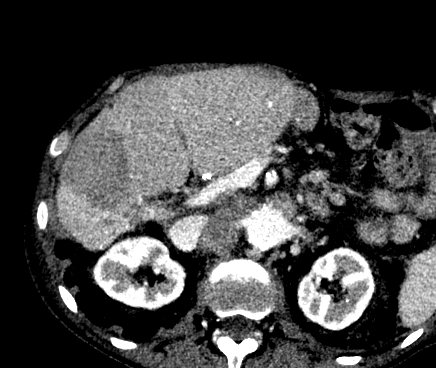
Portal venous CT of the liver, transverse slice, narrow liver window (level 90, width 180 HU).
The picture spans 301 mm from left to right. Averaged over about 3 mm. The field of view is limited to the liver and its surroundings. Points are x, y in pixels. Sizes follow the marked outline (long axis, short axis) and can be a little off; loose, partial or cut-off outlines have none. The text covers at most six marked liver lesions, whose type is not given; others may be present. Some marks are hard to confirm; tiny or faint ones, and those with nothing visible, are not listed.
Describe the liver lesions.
Hypoattenuating mass lesion in the right liver lobe, about 56 x 46 mm.
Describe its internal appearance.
It measures about 85 HU against about 110 HU in the liver around it.